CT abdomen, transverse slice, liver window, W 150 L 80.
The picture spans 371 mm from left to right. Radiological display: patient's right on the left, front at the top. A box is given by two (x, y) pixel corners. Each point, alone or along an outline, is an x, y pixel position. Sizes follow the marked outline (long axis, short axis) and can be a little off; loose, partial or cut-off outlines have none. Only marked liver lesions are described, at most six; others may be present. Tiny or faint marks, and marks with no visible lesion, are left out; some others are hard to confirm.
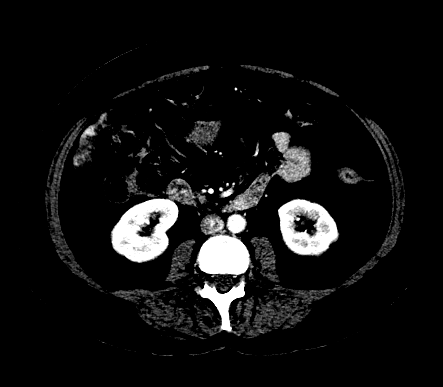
There is a mass lesion in the right lobe. It is larger on the slices above. Position: (89, 149).